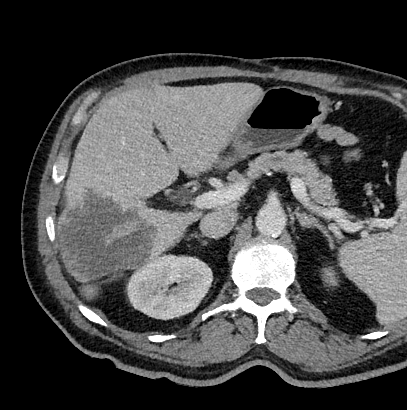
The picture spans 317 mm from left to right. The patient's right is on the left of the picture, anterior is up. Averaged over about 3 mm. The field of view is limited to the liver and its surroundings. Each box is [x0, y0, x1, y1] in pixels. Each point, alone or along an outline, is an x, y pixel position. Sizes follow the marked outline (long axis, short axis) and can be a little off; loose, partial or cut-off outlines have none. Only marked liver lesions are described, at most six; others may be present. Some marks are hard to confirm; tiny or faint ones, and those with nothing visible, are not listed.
CT of the upper abdomen, portal venous phase, transverse slice, soft-tissue window.
- Findings: A round hypoattenuating mass lesion is seen in the right lobe, abutting the liver capsule; it measures about 77 by 70 mm on this slice.
- Appearance: It measures about 30 HU against about 100 HU in the liver around it.
- Position: It lies within [58, 190, 156, 279].
- Impression: Round hypoattenuating mass lesion in the right lobe, up to 7.7 cm here.